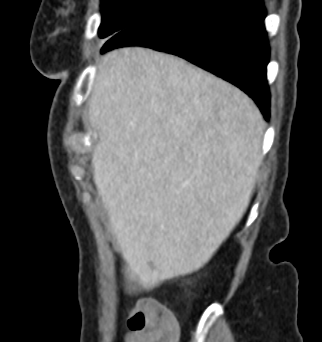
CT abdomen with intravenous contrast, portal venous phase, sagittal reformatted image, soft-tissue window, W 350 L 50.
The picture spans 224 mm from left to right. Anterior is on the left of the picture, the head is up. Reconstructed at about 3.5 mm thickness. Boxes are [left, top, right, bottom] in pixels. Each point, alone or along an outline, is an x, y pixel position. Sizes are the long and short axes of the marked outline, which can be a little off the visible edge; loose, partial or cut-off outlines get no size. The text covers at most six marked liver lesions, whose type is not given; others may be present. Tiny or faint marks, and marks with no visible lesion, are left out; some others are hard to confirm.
This plane shows a hypoattenuating focal lesion in the right lobe, about 0.8 x 0.6 cm. At this size it is too small to characterize. Its bounding box is [147, 260, 156, 269].